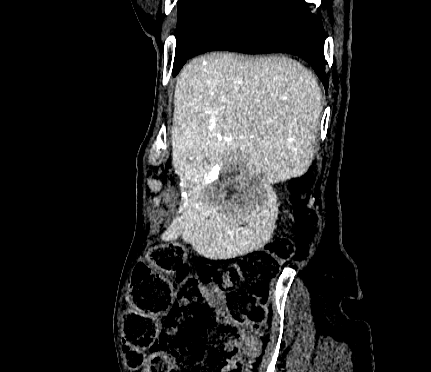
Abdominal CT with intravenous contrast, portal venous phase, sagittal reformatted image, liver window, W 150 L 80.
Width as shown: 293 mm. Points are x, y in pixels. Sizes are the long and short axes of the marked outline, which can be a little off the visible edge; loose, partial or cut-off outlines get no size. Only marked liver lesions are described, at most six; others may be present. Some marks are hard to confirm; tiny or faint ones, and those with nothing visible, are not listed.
FINDINGS: Hypoattenuating lesion in the right liver lobe. It is hypoattenuating to the liver parenchyma by about 30 HU (80 versus 110 HU). A markedly hyperattenuating focus of over 500 HU lies within it. Position: (233, 187).
IMPRESSION: Hypoattenuating lesion in the right liver lobe.